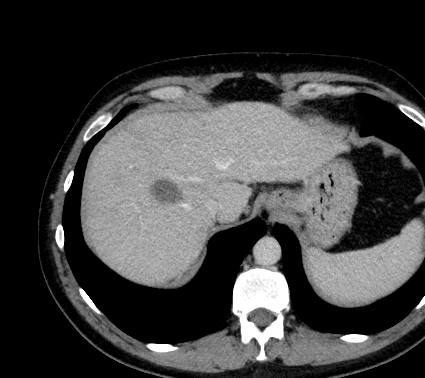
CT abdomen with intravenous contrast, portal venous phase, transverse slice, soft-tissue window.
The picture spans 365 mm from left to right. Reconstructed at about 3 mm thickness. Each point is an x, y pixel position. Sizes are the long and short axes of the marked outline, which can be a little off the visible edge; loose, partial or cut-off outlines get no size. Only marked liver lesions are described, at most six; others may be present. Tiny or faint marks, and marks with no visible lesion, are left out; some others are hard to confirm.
Description: There is an oval hypoattenuating, poorly enhancing lesion in the right lobe, measuring about 2.9 x 2.1 cm. It measures about 35 HU against about 110 HU in the liver around it.
Impression: Oval hypoattenuating, poorly enhancing lesion in the right lobe, up to 2.9 cm here.